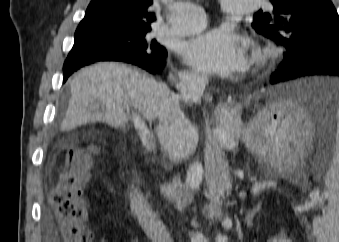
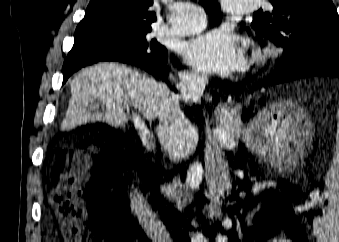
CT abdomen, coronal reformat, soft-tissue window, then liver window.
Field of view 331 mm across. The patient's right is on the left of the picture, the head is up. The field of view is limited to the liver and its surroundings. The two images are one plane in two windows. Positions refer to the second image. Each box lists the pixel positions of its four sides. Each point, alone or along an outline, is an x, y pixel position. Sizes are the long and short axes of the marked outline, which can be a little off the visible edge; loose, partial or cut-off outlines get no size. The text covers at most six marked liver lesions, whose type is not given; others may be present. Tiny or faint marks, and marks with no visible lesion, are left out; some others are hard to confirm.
{"findings": "This plane shows a rounded hypoattenuating lesion in the liver, about 19 x 17 mm.", "appearance": "It measures about 45 HU against about 75 HU in the liver around it.", "position": "left=87, top=98, right=105, bottom=114.", "impression": "Rounded hypoattenuating lesion in the liver, up to 1.9 cm here."}